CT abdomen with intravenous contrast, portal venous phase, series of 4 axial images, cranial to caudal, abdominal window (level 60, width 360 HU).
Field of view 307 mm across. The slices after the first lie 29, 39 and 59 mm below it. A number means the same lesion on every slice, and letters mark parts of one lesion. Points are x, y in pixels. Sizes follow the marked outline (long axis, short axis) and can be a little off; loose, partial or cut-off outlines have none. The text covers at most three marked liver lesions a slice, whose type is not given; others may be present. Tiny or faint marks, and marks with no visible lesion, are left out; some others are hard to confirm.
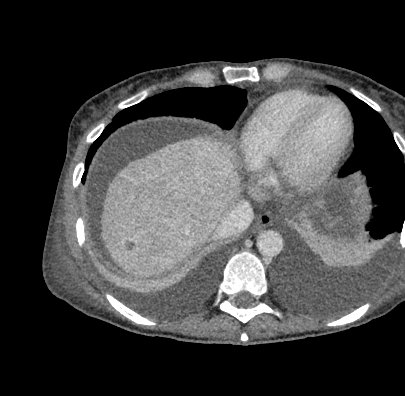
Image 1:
(1) There is a hypoattenuating lesion in the right lobe, measuring about 7 mm. It is too small to characterize. Position: (130, 245).
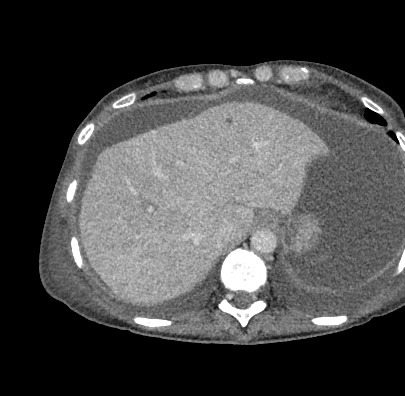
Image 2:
(2) A hypoattenuating lesion is seen in the left hepatic lobe; it measures about 5 mm on this slice. At this size it is too small to characterize. Position: (229, 120).
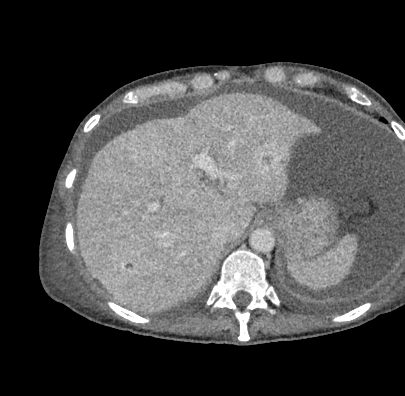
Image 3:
Two marked liver lesions are seen on this slice. (3) 8 mm hypoattenuating lesion in the left lobe, at (267, 160). (4) Hypoattenuating lesion in the right liver lobe, toward the back, at (128, 265). It is larger on the slices below.
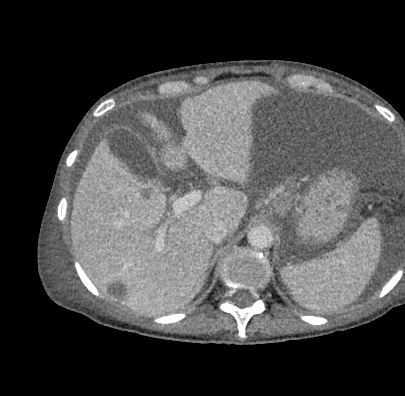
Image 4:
This slice shows two marked liver lesions. (5) Round poorly enhancing, hypoattenuating lesion, 16 by 14 mm, in the right lobe, toward the back, at (118, 290). (6) Rounded poorly enhancing, hypoattenuating lesion, 11 by 9 mm, in the right lobe, at (146, 193). Lesion 5 is hypoattenuating to the liver parenchyma by about 75 HU (40 versus 115 HU).
Impression: These slices show six marked liver lesions in both lobes. The largest is 1.5 x 1.4 x 1.5 cm in extent (transverse x anteroposterior x craniocaudal), about 1.8 mL.